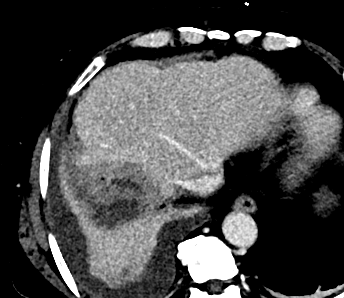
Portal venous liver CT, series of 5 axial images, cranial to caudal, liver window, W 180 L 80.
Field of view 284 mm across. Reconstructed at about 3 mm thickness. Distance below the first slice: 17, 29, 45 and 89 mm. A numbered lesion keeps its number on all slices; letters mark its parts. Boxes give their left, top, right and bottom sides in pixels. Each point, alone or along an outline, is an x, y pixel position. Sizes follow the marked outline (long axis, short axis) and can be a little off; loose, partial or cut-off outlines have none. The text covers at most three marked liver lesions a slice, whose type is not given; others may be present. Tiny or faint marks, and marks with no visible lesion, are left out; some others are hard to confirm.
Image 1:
This slice shows two marked liver lesions. (1) Hypoattenuating lesion, 8.3 x 6.0 cm, mainly in the right lobe, within left=63, top=161, right=159, bottom=229. (2) Hypoattenuating lesion, 0.6 cm, in the right hepatic lobe, toward the back, within left=122, top=268, right=128, bottom=274. At this size, lesion 2 is too small to characterize. Lesion 1 measures about 60 HU against about 100 HU in the liver around it. It is partially enhancing, ranging from about 25 to 85 HU.
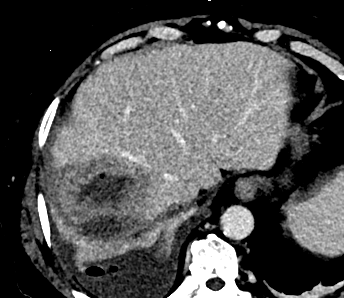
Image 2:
(1) Hypoattenuating lesion in the right lobe, about 8.9 x 7.3 cm. It measures about 60 HU against about 95 HU in the liver around it. It enhances only in part, measuring from about 20 to 85 HU. Position: left=48, top=155, right=152, bottom=240.
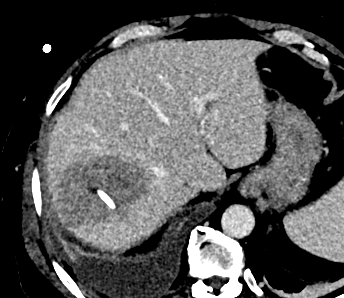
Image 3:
(1) There is an oval hypoattenuating mass in the right hepatic lobe, measuring about 8.5 x 5.6 cm. It is hypoattenuating to the liver parenchyma by about 35 HU (70 versus 105 HU). A markedly hyperattenuating focus of over 500 HU lies within it at (102, 194). Position: left=52, top=155, right=149, bottom=228.
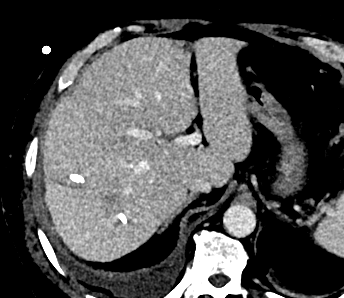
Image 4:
This slice shows at least two marked liver lesions. (1) Slightly hypoattenuating lesion, in the right lobe, at (111, 196). This slice passes near its lower end. (3) Hypoattenuating lesion, 0.9 cm, in the left liver lobe, subcapsular, within left=182, top=42, right=191, bottom=51. Lesion 1 is hypoattenuating to the liver parenchyma by about 15 HU (85 versus 100 HU).
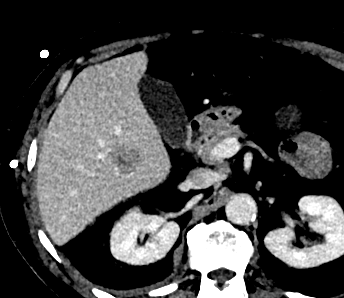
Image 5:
(4) A hypoattenuating lesion is seen in the right hepatic lobe; it measures about 2.6 x 2.1 cm on this slice. It is hypoattenuating to the liver parenchyma by about 25 HU (80 versus 105 HU). Its bounding box is left=110, top=147, right=140, bottom=173.
Summary: These slices show four marked liver lesions in both lobes.